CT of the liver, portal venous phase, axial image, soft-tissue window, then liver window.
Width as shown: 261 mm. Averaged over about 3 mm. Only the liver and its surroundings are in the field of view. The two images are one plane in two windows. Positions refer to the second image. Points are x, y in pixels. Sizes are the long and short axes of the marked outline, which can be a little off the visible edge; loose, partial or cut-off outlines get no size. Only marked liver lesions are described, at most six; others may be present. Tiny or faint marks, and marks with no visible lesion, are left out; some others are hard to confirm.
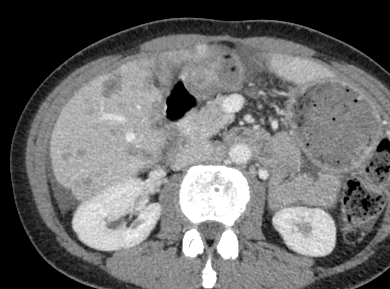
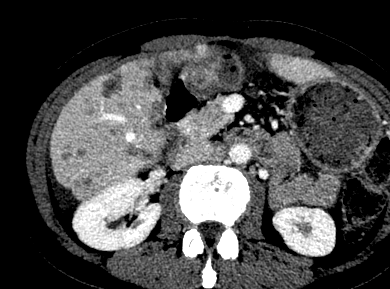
On this image: This slice shows five marked liver lesions. (1) Hypoattenuating lesion, 1.8 x 1.2 cm, in the right lobe, toward the front, at (112, 85). (2) Hypoattenuating lesion, in the right hepatic lobe, at (135, 151). (3) Hypoattenuating lesion, in the right liver lobe, at (85, 183). (4) 0.5 cm hypoattenuating lesion in the right lobe, at (81, 152). (5) Hypoattenuating lesion, 0.5 cm, in the right liver lobe, at (65, 156). Lesions 4 and 5 are too small to characterize. Lesion 1 measures about 65 HU against about 120 HU in the liver around it.
Conclusion: Multiple liver lesions in the right lobe. All are hypoattenuating to the liver.